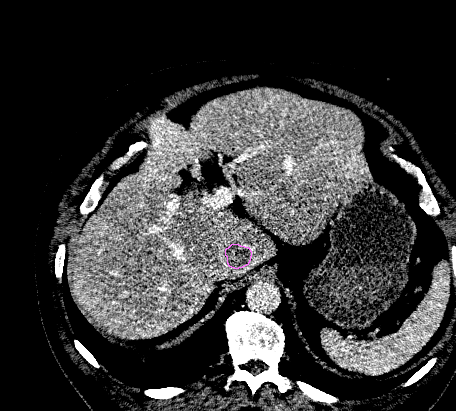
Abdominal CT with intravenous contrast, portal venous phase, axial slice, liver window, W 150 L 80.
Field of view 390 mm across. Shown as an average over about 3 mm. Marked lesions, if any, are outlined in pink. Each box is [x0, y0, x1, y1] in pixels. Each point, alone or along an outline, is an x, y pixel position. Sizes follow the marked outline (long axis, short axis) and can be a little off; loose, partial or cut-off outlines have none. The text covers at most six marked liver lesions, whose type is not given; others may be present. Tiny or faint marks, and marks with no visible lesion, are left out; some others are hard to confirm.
Findings: A rounded hypoattenuating lesion is seen in the liver; it measures about 22 by 19 mm on this slice. Its attenuation is about 60 HU; the adjacent liver is about 90 HU.
Summary: Rounded hypoattenuating lesion, 2.2 cm, in the liver.